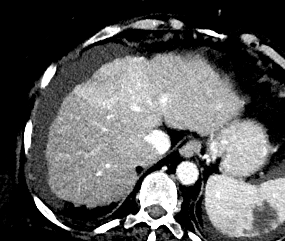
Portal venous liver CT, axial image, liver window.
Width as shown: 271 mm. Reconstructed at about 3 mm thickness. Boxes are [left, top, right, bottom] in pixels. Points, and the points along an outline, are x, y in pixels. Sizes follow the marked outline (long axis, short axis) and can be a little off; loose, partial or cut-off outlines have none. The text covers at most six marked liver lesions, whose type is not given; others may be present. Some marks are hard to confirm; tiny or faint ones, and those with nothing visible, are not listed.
Large slightly hyperattenuating lesion in the liver. Its attenuation is about 100 HU; the adjacent liver is about 85 HU. Position: (109, 85).